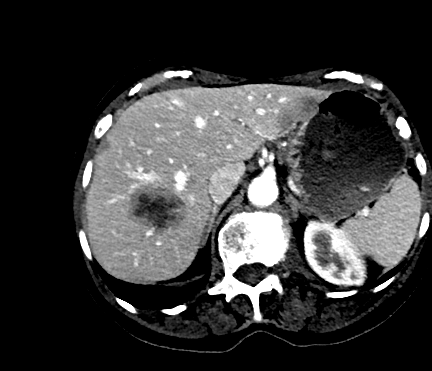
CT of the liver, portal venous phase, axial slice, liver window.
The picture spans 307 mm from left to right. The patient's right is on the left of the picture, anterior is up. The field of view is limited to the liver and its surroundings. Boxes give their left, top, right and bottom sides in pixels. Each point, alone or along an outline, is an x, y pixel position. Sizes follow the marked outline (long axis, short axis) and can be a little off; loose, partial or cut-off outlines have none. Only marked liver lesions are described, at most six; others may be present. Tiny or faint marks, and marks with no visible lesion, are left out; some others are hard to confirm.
Findings: Two focal liver lesions are marked on this slice. (1) 40 x 32 mm hypoattenuating lesion in the right liver lobe, within left=130, top=185, right=184, bottom=229. (2) Hypoattenuating mass lesion, 30 x 13 mm overall, in the left lobe, outline (308, 98) (314, 100) (314, 107) (304, 117) (300, 118) (292, 127) (282, 127) (279, 121) (279, 115) (281, 112) (287, 110) (299, 113) (305, 100). Lesion 1 is hypoattenuating to the liver parenchyma by about 55 HU (65 versus 120 HU). It is partially enhancing, ranging from about 35 to 95 HU.
IMPRESSION: Multiple liver lesions in both lobes, up to 4.0 cm here.